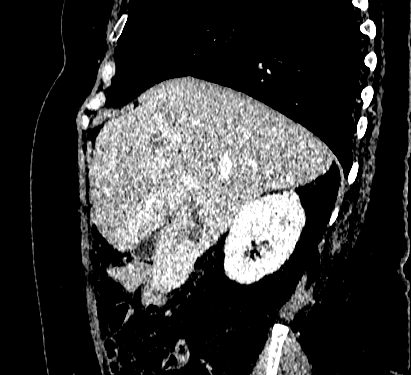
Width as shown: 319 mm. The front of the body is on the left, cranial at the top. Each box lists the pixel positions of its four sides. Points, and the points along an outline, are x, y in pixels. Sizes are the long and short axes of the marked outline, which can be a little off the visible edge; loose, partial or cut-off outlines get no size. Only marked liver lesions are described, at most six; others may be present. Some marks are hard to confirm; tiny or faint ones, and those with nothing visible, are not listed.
CT of the liver, sagittal reformat, liver window.
Description: This plane shows two marked liver lesions. (1) 3.1 x 1.1 cm hypoattenuating lesion in the right liver lobe, within left=188, top=201, right=201, bottom=240. (2) 1.4 x 1.3 cm rounded hypoattenuating focal lesion in the liver, within left=149, top=132, right=165, bottom=149. Lesion 1 is hypoattenuating to the liver parenchyma by about 50 HU (30 versus 80 HU).
IMPRESSION: Multiple liver lesions, up to 3.1 cm here.